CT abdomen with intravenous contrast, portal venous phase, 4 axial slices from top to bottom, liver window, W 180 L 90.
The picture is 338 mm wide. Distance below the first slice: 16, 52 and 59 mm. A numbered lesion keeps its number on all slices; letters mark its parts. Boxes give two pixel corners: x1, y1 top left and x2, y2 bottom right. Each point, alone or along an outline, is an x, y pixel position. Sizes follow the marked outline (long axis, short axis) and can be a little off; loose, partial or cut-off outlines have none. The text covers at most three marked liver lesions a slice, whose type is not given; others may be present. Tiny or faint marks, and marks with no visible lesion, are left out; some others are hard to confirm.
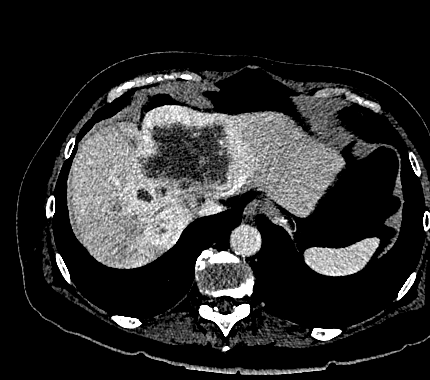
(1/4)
One marked liver lesion appears as two separate parts on this slice. (1a) Heterogeneously enhancing part, 100 by 86 mm, in the liver, within x1=126 y1=107 x2=239 y2=209. (1b) Faintly hyperattenuating part, mainly in the right lobe, subcapsular, at (166, 229). Part 1a is partially enhancing, ranging from about 20 to 145 HU.
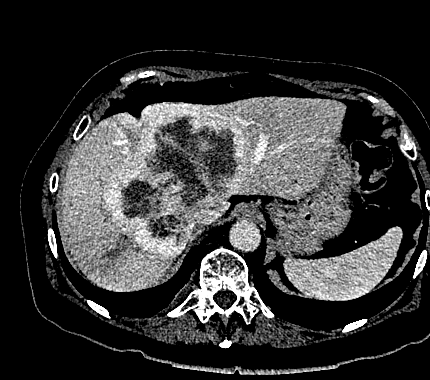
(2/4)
(1) This slice shows a large heterogeneously enhancing mass in the liver. It enhances only in part, measuring from about 20 to 150 HU. Position: (188, 155).
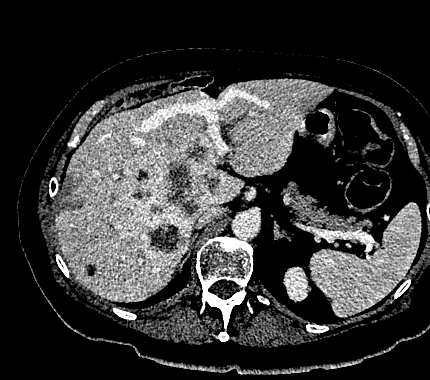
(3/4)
There are at least seven marked areas on this slice; they are parts of at least three liver lesions. (1a) Hypoattenuating part in the liver, at (182, 187). This slice passes near its lower end. (1b) Hypoattenuating part mainly in the right lobe, at (167, 238). It is larger on the slices above. (2) Hypoattenuating lesion in the right liver lobe, at (69, 199). Part 1a's attenuation is about 65 HU; the adjacent liver is about 120 HU. It is partially enhancing, ranging from about 30 to 120 HU.
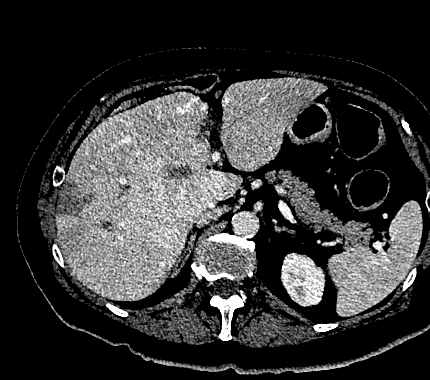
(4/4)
Two marked liver lesions are seen on this slice. (2) 32 by 28 mm rounded hypoattenuating mass in the right hepatic lobe, within x1=54 y1=180 x2=92 y2=215. (1) Oval hypoattenuating lesion, in the liver, at (177, 173). This slice passes near its lower end. Lesion 2's attenuation is about 65 HU; the adjacent liver is about 105 HU.
Summary: Marked liver lesions in both lobes, with areas that join one another between slices.